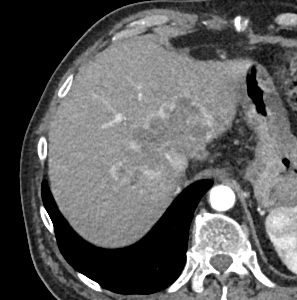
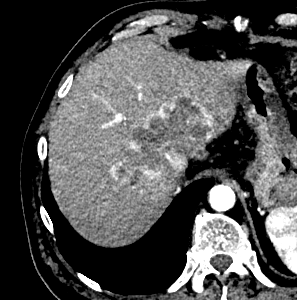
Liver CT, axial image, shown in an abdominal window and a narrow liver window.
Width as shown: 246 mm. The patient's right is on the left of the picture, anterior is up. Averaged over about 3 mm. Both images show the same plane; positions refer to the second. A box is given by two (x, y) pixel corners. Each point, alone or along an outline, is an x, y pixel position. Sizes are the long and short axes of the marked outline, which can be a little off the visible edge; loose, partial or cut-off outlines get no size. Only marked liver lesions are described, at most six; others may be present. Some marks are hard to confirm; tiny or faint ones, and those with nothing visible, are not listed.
Findings: This slice shows a large hypoattenuating lesion in the liver. It measures about 55 HU against about 80 HU in the liver around it. It could be a cluster of lesions or two adjacent lesions that have merged. Position: (183, 129).
IMPRESSION: Large hypoattenuating lesion in the liver on this slice.